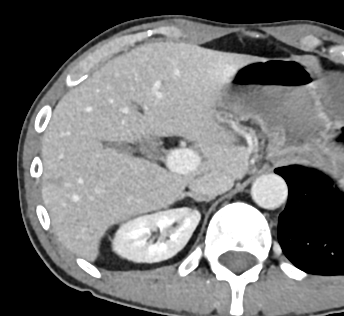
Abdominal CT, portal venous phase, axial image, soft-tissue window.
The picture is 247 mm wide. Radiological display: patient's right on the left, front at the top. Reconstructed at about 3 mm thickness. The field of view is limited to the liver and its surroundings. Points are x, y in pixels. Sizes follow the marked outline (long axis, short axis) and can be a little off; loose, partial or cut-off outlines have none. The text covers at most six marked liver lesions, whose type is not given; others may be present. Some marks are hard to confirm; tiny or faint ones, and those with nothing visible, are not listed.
On this image: This slice shows a hypoattenuating focal lesion in the right lobe, about 9 x 6 mm. It lies at (58, 181).
Summary: Hypoattenuating focal lesion, 9 mm, in the right lobe.